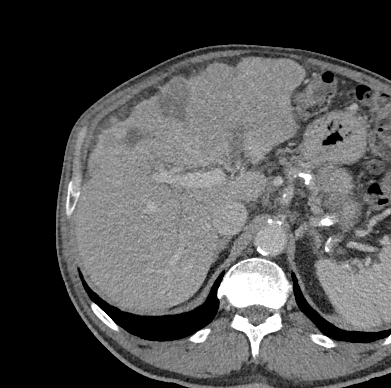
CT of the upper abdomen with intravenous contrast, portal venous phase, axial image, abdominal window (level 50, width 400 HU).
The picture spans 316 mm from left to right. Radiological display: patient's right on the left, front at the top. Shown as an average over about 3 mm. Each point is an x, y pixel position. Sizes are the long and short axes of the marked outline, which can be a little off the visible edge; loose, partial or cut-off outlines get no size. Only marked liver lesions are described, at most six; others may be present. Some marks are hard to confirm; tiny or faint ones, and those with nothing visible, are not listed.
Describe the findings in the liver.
This slice shows at least two marked liver lesions. (1) Poorly enhancing, hypoattenuating lesion in the liver, at (173, 102). This slice passes near its lower end. (2) 2.0 x 1.6 cm hypoattenuating focal lesion in the right hepatic lobe, at (134, 135).
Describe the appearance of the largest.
Lesion 1 measures about 35 HU against about 70 HU in the liver around it.